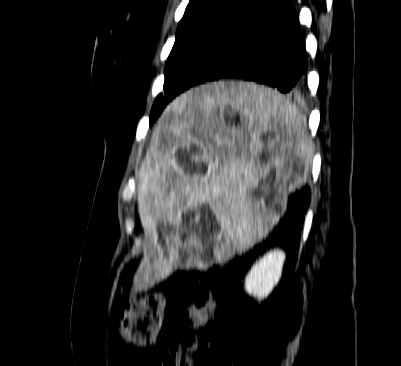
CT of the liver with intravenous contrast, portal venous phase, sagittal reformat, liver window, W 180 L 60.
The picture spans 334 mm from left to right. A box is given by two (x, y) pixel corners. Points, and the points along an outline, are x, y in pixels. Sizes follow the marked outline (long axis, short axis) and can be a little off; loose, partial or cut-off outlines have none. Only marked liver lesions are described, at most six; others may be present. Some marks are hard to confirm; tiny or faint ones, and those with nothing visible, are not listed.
{"findings": "This plane shows four marked areas, which belong to two liver lesions. (1a) Large hypoattenuating part, in the right hepatic lobe, at (275, 150). (2) 59 by 54 mm hypoattenuating lesion in the right liver lobe, outline (203, 201) (205, 204) (209, 204) (219, 225) (214, 260) (211, 263) (202, 263) (201, 266) (176, 266) (175, 263) (166, 260) (164, 257) (162, 246) (158, 242) (158, 225) (160, 222) (175, 222) (184, 207) (202, 204). (1b) Large hypoattenuating part, in the right liver lobe, at (188, 145). (1c) Lobulated hypoattenuating part, in the right lobe, at (232, 119).", "appearance": "Part 1a is hypoattenuating to the liver parenchyma by about 25 HU (45 versus 70 HU). It may consist of adjoining lesions.", "impression": "Multiple liver lesions in the right lobe. All are hypoattenuating to the liver."}